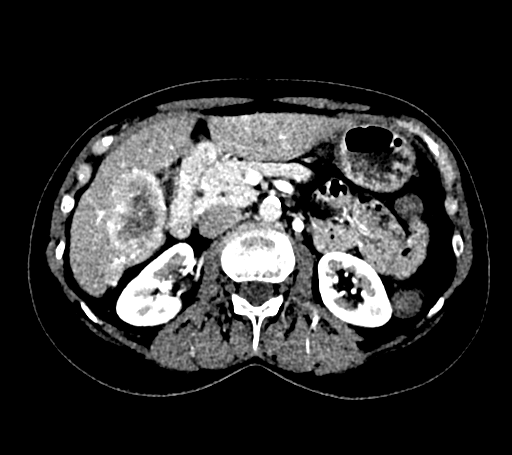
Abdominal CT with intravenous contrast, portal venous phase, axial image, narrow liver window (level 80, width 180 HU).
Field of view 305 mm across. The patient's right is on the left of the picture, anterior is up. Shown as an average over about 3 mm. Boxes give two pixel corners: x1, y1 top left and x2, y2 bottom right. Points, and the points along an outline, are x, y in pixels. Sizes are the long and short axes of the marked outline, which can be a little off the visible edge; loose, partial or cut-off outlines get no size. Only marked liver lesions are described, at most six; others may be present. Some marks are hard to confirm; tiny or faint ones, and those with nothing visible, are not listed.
Findings: Oval mass lesion with heterogeneous enhancement in the right liver lobe, subcapsular, about 55 by 34 mm. Its values run from about 55 to 150 HU. It lies within x1=107 y1=169 x2=163 y2=260.
Impression: Oval mass lesion with heterogeneous enhancement in the right liver lobe, up to 5.5 cm here.